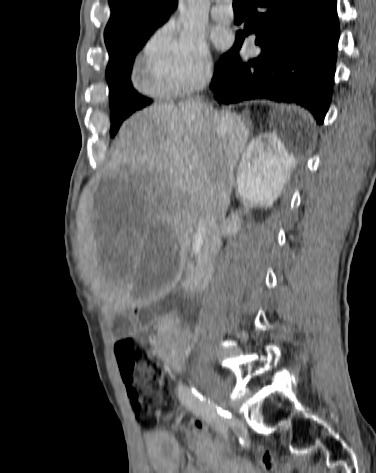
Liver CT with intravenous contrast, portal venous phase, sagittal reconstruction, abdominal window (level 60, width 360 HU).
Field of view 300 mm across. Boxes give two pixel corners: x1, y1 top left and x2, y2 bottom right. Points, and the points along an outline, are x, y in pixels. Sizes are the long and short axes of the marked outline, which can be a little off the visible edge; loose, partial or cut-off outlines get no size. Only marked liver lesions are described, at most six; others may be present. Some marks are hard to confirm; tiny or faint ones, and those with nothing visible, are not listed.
This plane shows two marked areas that join into one lesion outside it. (1a) Large hypoattenuating part in the liver, at (138, 214). (1b) Hypoattenuating part mainly in the left lobe, abutting the liver capsule, at (145, 134). Part 1a is hypoattenuating to the liver parenchyma by about 45 HU (45 versus 90 HU). It is partially enhancing, ranging from about 25 to 80 HU.